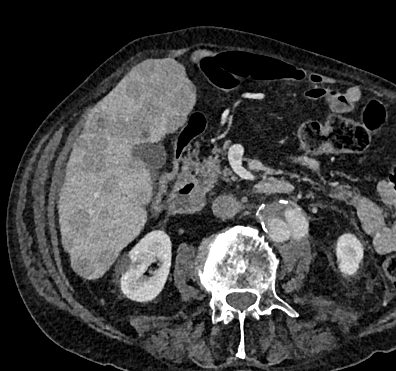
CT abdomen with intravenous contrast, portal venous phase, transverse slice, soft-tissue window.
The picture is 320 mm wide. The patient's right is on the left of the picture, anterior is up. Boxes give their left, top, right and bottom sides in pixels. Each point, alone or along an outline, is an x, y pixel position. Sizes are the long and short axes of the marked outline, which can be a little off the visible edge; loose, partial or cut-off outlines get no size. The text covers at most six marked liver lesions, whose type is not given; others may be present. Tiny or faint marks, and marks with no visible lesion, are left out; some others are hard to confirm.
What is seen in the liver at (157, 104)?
Large hypoattenuating mass lesion in the liver. It is hypoattenuating to the liver parenchyma by about 20 HU (75 versus 95 HU). Its outline is notched, as when neighboring lesions touch.
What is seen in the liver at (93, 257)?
Lobulated hypoattenuating lesion in the right liver lobe, subcapsular. It is hypoattenuating to the liver parenchyma by about 20 HU (80 versus 100 HU). It may consist of adjoining lesions.
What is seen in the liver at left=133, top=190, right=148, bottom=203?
Hypoattenuating lesion in the right lobe, about 14 by 11 mm. It measures about 75 HU against about 100 HU in the liver around it.